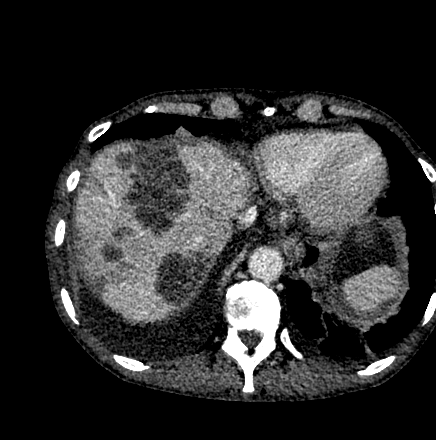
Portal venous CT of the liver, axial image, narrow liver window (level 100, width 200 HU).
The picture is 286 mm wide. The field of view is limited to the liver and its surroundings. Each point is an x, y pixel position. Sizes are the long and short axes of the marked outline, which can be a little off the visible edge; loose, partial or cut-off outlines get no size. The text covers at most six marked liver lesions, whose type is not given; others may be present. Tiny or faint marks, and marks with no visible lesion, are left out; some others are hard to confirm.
On this image: One marked liver lesion appears as at least three separate parts on this slice. (1a) Hypoattenuating, poorly enhancing part, 6.4 x 4.8 cm, in the liver, at (157, 192). (1b) Hypoattenuating, poorly enhancing part, 4.0 x 3.1 cm, mainly in the right lobe, at (180, 277). (1c) Lobulated hypoattenuating, poorly enhancing part in the right hepatic lobe, 2.6 x 1.6 cm overall, at (111, 251). Part 1a measures about 50 HU against about 115 HU in the liver around it.